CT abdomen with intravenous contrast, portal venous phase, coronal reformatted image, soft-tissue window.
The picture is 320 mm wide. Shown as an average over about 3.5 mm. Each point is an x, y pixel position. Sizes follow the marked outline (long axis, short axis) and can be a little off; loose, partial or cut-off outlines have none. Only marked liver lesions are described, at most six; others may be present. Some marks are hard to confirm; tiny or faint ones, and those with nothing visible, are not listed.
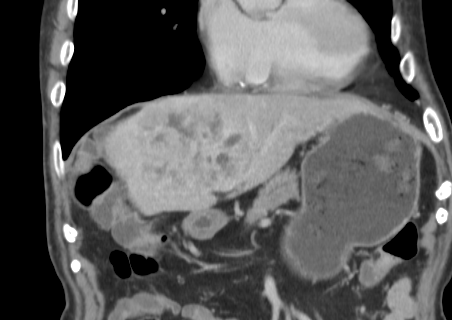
- Findings: There is a large heterogeneously enhancing mass in the liver.
- Appearance: It ranges from about 50 to 120 HU.
- Position: (188, 141).
- Impression: Large heterogeneously enhancing mass in the liver on this plane.